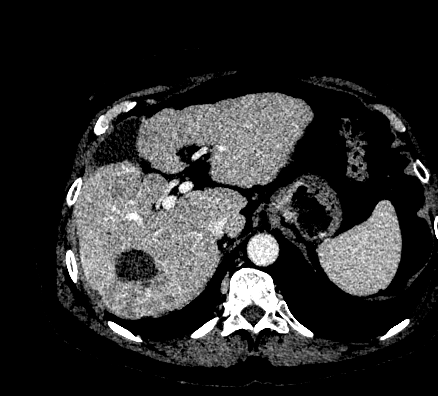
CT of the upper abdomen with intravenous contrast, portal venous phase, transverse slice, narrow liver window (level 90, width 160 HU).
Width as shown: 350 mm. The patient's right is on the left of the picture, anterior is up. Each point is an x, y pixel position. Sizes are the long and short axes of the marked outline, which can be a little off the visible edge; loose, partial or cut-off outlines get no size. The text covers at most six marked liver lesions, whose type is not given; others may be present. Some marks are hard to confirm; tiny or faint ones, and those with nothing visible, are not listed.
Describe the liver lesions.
Two marked liver lesions are seen on this slice. (1) 34 by 27 mm hypoattenuating mass lesion in the right lobe, toward the back, at (134, 265). (2) 25 by 20 mm slightly hypoattenuating lesion in the right liver lobe, at (125, 187).
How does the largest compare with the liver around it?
Lesion 1 is hypoattenuating to the liver parenchyma by about 75 HU (30 versus 105 HU). Its margin is well defined.